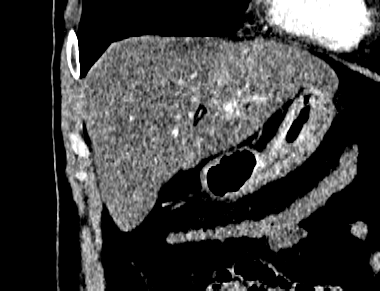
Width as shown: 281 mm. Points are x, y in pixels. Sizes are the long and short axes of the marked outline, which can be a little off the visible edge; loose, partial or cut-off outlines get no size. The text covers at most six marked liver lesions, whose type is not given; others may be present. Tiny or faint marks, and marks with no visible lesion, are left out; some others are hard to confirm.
Liver CT, coronal reformatted image, narrow liver window (level 40, width 160 HU).
{"findings": "Lesion in the left lobe.", "position": "It lies at (222, 77).", "impression": "Lesion in the left lobe on this plane."}